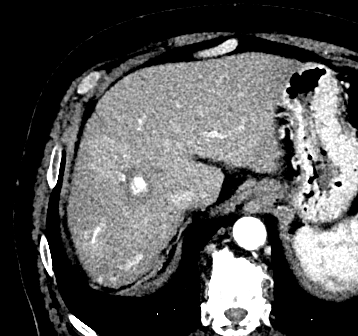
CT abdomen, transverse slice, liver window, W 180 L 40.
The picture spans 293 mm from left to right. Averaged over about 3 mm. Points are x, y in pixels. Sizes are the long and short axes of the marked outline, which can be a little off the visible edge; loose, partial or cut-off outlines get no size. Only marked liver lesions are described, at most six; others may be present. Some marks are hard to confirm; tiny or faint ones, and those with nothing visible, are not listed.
Heterogeneous lesion in the right lobe. Position: (139, 189).